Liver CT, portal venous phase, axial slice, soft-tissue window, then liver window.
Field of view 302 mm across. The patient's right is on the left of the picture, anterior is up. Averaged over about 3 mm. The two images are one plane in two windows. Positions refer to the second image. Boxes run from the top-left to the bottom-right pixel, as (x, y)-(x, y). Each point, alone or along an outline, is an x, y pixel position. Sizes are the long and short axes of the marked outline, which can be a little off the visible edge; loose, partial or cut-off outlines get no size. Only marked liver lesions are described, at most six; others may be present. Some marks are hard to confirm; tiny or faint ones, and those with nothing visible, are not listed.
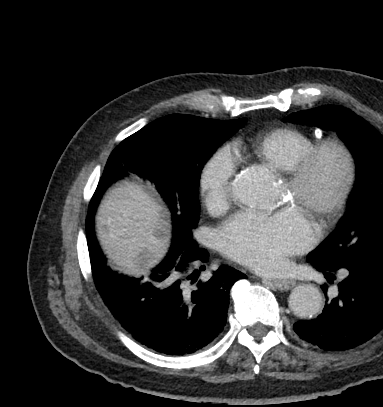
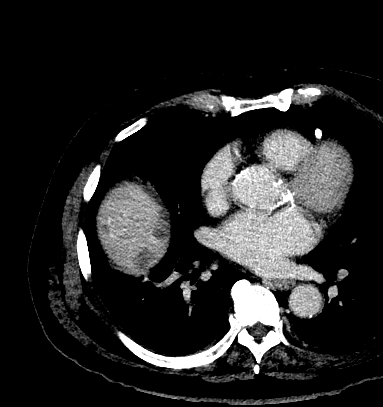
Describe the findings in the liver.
This slice shows three marked areas, which belong to two liver lesions. (1a) Hypoattenuating, poorly enhancing part, in the right hepatic lobe, at (162, 228). This slice passes near its upper end. (2) Round poorly enhancing, hypoattenuating focal lesion, 16 x 15 mm, in the right lobe, toward the back, within (134, 249)-(153, 268). (1b) Hypoattenuating part, in the right lobe, at (104, 227). This slice passes near its upper end.
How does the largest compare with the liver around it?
Part 1a measures about 50 HU against about 95 HU in the liver around it.